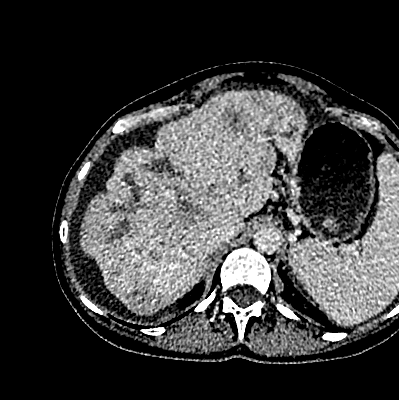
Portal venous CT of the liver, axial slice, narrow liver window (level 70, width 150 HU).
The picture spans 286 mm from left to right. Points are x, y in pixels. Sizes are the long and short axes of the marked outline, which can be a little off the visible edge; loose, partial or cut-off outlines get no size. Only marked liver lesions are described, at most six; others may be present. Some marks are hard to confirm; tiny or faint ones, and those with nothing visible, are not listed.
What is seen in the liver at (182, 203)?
Hypoattenuating focal lesion in the liver. It measures about 55 HU against about 85 HU in the liver around it.
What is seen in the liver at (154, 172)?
Large hypoattenuating lesion mainly in the right lobe. It measures about 60 HU against about 90 HU in the liver around it. It is partially enhancing, ranging from about 30 to 100 HU. It could be a cluster of lesions or two adjacent lesions that have merged.
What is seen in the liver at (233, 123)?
Hypoattenuating lesion in the left lobe. Its attenuation is about 70 HU; the adjacent liver is about 90 HU.